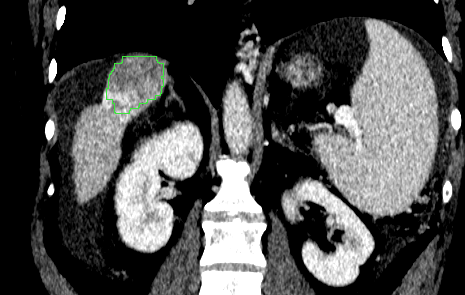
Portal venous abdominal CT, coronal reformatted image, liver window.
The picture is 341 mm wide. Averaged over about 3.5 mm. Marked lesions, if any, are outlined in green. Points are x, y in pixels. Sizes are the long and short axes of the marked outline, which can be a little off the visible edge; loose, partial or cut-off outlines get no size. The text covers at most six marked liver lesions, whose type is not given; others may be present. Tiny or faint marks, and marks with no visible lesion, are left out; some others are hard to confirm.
{"findings": "A hypoattenuating mass is seen in the right hepatic lobe; it measures about 5.0 x 3.9 cm on this plane.", "appearance": "It is hypoattenuating to the liver parenchyma by about 20 HU (85 versus 105 HU). It shows heterogeneous contrast enhancement, from about 60 to 125 HU.", "impression": "Hypoattenuating mass in the right hepatic lobe, 5.0 cm on this plane."}